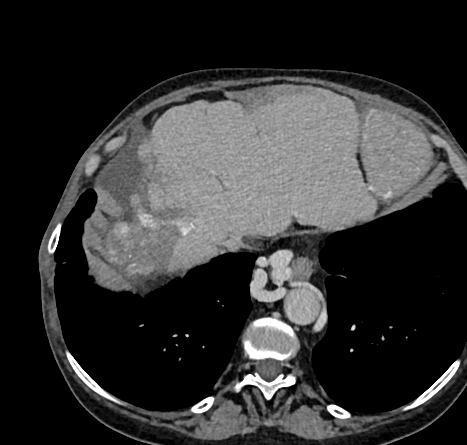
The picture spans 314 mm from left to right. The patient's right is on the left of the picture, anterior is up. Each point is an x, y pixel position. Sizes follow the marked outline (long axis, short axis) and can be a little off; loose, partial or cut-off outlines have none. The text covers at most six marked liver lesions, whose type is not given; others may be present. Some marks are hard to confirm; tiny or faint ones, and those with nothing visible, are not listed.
CT of the liver, portal venous phase, transverse slice, soft-tissue window.
On this image: There is a hypoattenuating lesion in the right liver lobe. It is hypoattenuating to the liver parenchyma by about 25 HU (55 versus 80 HU). It lies at (154, 249).
IMPRESSION: Hypoattenuating lesion in the right liver lobe on this slice.